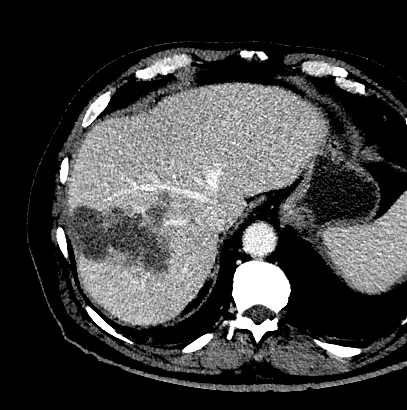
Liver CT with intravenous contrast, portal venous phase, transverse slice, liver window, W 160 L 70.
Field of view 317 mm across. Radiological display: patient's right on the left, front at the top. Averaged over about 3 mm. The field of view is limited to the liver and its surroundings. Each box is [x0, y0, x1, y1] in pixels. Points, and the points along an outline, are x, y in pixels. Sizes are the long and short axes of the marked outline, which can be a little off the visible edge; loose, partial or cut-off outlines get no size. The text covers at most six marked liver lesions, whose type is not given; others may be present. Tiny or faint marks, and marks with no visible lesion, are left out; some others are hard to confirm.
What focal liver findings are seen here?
This slice shows a hypoattenuating, poorly enhancing mass in the right lobe, about 8.7 x 6.3 cm overall.
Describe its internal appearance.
Its attenuation is about 40 HU; the adjacent liver is about 95 HU. Its outline is notched, as when neighboring lesions touch.
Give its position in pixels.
Position: [68, 192, 169, 273].